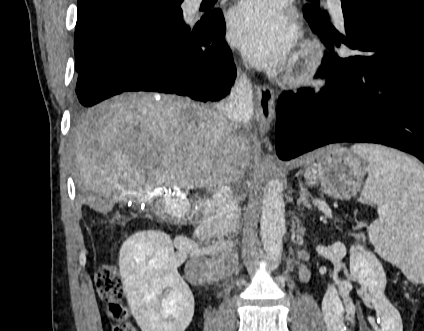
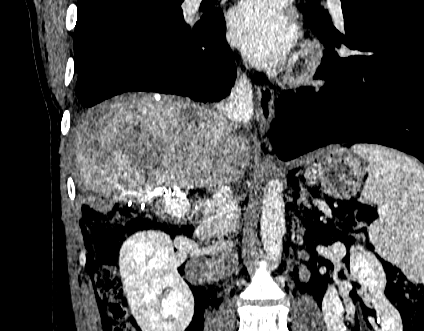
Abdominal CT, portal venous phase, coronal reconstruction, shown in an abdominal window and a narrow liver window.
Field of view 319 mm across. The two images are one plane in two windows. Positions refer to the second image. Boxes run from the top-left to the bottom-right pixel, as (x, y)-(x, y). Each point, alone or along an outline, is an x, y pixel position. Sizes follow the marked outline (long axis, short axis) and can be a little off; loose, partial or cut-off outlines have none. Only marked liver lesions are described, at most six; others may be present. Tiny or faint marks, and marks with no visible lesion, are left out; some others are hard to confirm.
{"findings": "There are three marked areas on this plane; they are parts of two liver lesions. (1a) Hypoattenuating part, in the right lobe, at (146, 153). (1b) Faintly hypoattenuating part, in the right hepatic lobe, at (101, 159). (2) Rounded hypoattenuating lesion, 16 by 13 mm, in the right hepatic lobe, within (180, 108)-(198, 124).", "appearance": "Part 1a's attenuation is about 65 HU; the adjacent liver is about 90 HU.", "impression": "Multiple liver lesions in the right lobe. All are hypoattenuating to the liver."}